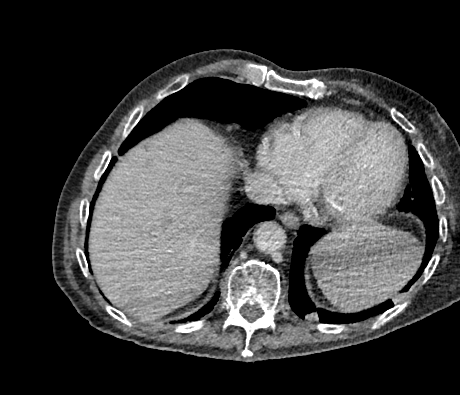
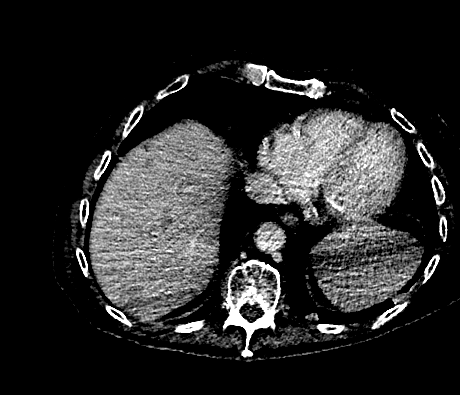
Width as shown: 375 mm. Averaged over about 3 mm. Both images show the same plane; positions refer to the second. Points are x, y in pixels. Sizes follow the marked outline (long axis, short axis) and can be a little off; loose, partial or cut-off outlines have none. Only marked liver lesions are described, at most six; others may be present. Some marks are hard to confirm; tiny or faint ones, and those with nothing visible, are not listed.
Abdominal CT with intravenous contrast, portal venous phase, axial slice, shown in an abdominal window and a narrow liver window.
A hypoattenuating lesion is seen in the right lobe, anteriorly, abutting the liver capsule. Position: (146, 145).